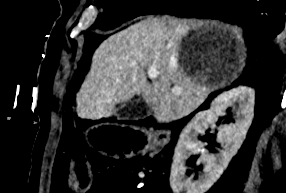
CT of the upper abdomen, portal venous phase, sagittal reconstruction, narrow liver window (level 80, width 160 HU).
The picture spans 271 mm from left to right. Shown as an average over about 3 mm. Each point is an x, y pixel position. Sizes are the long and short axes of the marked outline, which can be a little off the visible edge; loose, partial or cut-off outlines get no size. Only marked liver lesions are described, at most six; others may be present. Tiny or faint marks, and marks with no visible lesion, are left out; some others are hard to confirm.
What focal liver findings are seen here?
This plane shows a poorly enhancing, hypoattenuating lesion in the right hepatic lobe, about 6.4 x 6.2 cm.
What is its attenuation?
It is hypoattenuating to the liver parenchyma by about 55 HU (35 versus 90 HU).